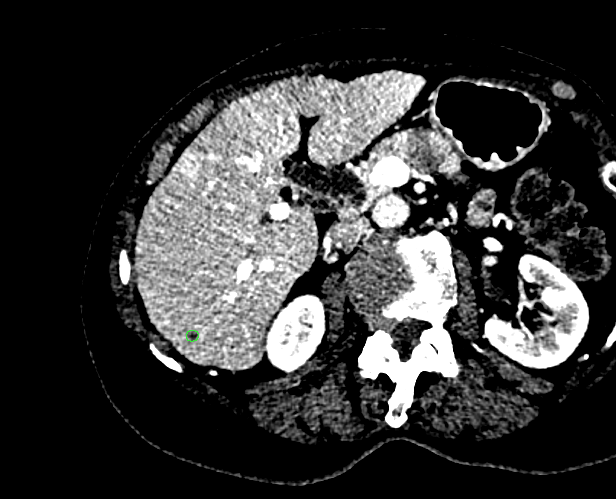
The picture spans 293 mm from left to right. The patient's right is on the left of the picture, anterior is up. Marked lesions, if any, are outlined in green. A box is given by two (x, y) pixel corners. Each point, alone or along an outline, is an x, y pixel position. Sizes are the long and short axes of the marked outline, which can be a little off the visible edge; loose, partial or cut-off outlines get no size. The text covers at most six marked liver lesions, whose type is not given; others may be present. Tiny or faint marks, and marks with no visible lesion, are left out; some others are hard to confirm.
CT of the liver, transverse slice, liver window, W 200 L 120.
There is a hypoattenuating focal lesion in the right hepatic lobe, measuring about 5 mm. It is too small to characterize.